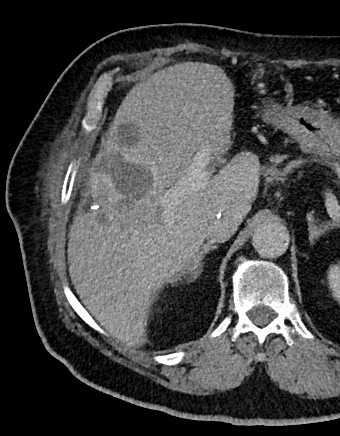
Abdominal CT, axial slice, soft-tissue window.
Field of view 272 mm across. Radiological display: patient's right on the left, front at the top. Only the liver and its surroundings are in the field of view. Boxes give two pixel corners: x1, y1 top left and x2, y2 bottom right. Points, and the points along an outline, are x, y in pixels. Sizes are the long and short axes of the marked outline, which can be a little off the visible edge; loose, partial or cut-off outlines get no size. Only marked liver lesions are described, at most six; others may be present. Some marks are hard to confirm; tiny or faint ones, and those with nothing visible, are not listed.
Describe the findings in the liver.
One marked liver lesion appears as four separate parts on this slice. (1a) Lobulated hypoattenuating part, 50 x 40 mm overall, in the right lobe, outline 113,154 120,154 127,161 140,165 148,170 152,177 150,189 142,197 134,200 129,208 125,211 118,211 114,208 115,203 121,197 121,195 114,188 110,176 106,173 97,172 94,170 94,164 99,158 102,156. (1b) Round hypoattenuating part, 22 x 21 mm, in the right lobe, outline 126,123 135,124 139,128 140,133 140,140 137,144 128,147 120,145 117,139 117,127 120,124. (1c) Hypoattenuating part in the right liver lobe, at (87, 206). (1d) 13 x 10 mm hypoattenuating part in the right liver lobe, outline 99,211 104,211 107,213 109,219 107,224 101,224 98,222 97,214.
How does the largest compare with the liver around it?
Part 1a is hypoattenuating to the liver parenchyma by about 40 HU (25 versus 65 HU). Its outline is notched, as when neighboring lesions touch.